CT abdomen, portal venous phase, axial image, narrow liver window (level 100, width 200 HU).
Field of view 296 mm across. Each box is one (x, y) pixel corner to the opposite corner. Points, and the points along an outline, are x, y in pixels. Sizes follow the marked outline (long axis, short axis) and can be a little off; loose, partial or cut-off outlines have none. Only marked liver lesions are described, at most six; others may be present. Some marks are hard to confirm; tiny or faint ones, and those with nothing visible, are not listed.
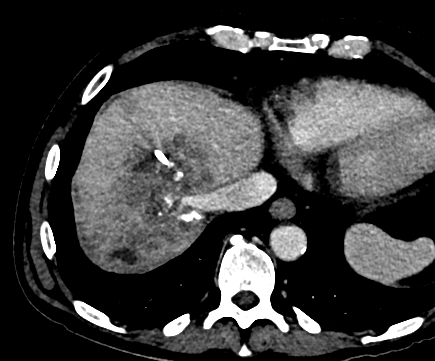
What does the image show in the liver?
There is a large lobulated hypoattenuating mass mainly in the right lobe.
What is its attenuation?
It is hypoattenuating to the liver parenchyma by about 30 HU (75 versus 105 HU). It is heterogeneous, ranging from about 35 to 110 HU. Its outline is notched, as when neighboring lesions touch. A markedly hyperattenuating focus of over 1000 HU lies within it at (163, 159).
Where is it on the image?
Location on the image: (150, 188).